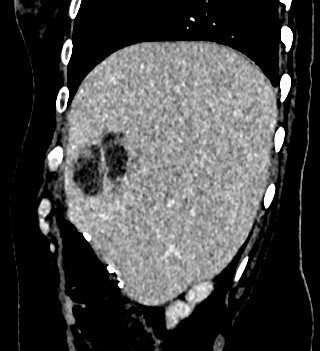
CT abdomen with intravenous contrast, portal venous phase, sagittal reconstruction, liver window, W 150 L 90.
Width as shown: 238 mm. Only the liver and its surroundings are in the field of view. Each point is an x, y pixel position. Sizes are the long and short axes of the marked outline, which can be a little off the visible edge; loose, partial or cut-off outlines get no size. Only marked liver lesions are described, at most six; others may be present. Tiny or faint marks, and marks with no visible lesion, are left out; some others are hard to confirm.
Findings: There is a hypoattenuating lesion in the right liver lobe, toward the front, measuring about 54 x 36 mm. It is hypoattenuating to the liver parenchyma by about 65 HU (45 versus 110 HU). It is partially enhancing, ranging from about 20 to 90 HU.
Summary: Hypoattenuating lesion in the right liver lobe, 5.4 cm on this plane.